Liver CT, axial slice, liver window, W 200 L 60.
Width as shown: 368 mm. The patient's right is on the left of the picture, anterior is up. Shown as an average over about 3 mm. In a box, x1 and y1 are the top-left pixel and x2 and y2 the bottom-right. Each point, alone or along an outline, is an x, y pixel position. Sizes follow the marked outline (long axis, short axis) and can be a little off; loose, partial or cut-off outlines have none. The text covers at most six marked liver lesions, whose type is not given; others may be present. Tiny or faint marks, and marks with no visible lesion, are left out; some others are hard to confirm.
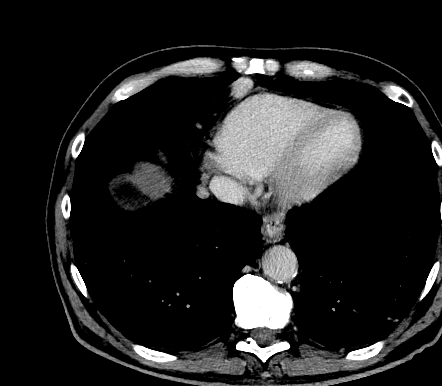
- Findings: This slice shows a hypoattenuating lesion in the right lobe, subcapsular. This slice passes near its upper end.
- Appearance: It measures about 35 HU against about 85 HU in the liver around it.
- Position: (151, 180).
- Impression: Hypoattenuating lesion in the right lobe on this slice.